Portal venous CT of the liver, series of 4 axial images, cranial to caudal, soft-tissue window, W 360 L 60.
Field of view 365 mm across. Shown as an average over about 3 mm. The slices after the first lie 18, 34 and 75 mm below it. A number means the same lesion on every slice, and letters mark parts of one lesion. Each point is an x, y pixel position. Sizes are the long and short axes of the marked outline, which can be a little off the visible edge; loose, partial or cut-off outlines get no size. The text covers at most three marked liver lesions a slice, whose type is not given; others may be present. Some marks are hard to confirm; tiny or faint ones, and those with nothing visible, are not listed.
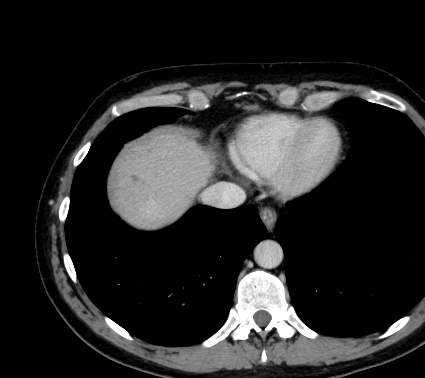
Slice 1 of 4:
(1) Hypoattenuating lesion in the right liver lobe, about 0.4 cm. It is too small to characterize. It lies at (134, 177).
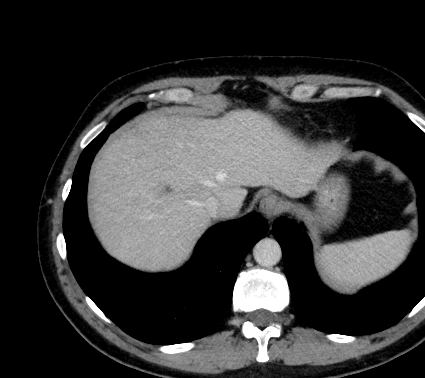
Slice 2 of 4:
(2) This slice shows a hypoattenuating lesion in the right lobe. This slice passes near its upper end. Position: (167, 189).
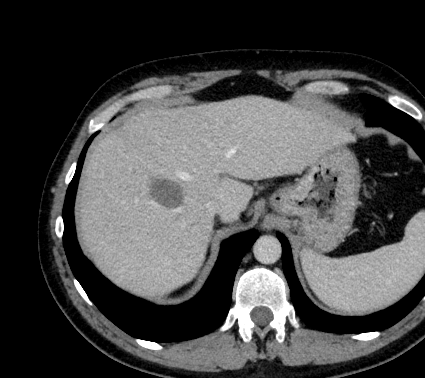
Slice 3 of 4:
(2) There is an ovoid poorly enhancing, hypoattenuating mass lesion mainly in the right lobe, measuring about 3.2 x 2.3 cm. It is hypoattenuating to the liver parenchyma by about 70 HU (40 versus 110 HU).
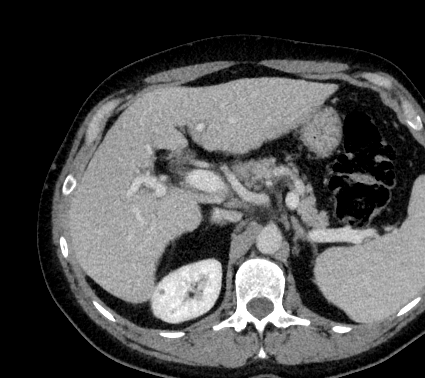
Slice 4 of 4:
No marked lesion here. The liver measures about 110 HU.
Conclusion: Two liver lesions are marked in the scan in the right lobe.